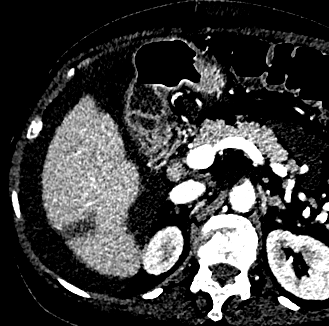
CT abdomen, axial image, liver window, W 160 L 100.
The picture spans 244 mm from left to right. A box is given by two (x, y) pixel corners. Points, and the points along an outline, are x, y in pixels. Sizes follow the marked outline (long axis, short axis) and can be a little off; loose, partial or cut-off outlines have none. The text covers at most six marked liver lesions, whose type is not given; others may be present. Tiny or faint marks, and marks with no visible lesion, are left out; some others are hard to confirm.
- Findings: A hypoattenuating focal lesion is seen in the right lobe, posteriorly. This slice passes near its lower end.
- Appearance: Its attenuation is about 60 HU; the adjacent liver is about 120 HU.
- Position: (87, 226).
- Impression: Hypoattenuating focal lesion in the right lobe on this slice.